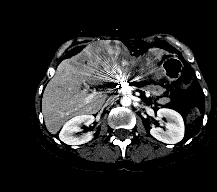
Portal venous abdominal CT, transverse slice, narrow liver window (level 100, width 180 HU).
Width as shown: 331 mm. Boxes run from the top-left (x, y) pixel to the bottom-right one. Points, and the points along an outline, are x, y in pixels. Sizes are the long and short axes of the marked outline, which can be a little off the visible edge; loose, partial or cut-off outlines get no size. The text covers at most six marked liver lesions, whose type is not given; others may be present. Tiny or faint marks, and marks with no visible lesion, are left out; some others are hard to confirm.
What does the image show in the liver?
Large lobulated hypoattenuating lesion mostly in the left hepatic lobe.
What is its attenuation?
It is hypoattenuating to the liver parenchyma by about 25 HU (80 versus 105 HU). It may consist of adjoining lesions.
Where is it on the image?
It lies at (114, 52).